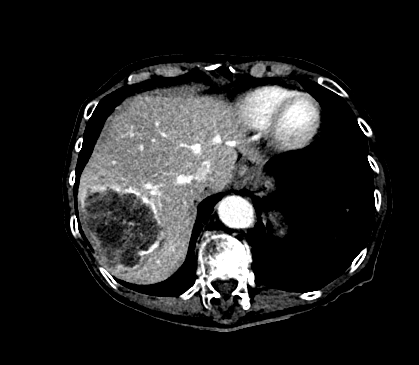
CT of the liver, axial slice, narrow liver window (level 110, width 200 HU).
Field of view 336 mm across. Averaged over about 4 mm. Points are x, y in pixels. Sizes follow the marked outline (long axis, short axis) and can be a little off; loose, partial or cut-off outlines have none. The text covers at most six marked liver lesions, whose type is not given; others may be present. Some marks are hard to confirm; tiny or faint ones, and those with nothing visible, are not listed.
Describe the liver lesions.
A hypoattenuating lesion is seen in the right liver lobe; it measures about 68 x 53 mm on this slice.
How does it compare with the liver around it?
It is hypoattenuating to the liver parenchyma by about 80 HU (50 versus 130 HU).